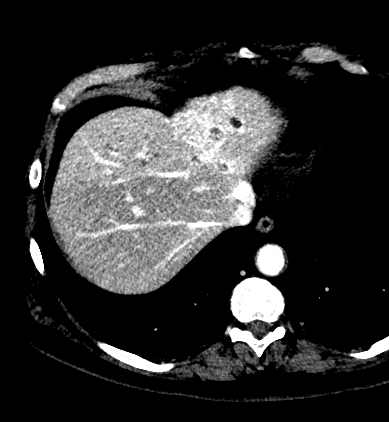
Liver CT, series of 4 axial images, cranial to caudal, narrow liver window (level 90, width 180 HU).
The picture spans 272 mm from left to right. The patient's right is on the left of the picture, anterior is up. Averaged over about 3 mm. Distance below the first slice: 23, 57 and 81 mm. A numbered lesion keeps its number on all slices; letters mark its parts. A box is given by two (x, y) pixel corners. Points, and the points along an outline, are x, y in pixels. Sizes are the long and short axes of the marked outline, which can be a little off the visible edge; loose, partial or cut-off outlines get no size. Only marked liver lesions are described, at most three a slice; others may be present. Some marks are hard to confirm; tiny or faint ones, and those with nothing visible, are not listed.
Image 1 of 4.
(1) This slice shows a hypoattenuating focal lesion in the left hepatic lobe, about 0.8 x 0.6 cm. It is too small to characterize. Position: (231, 118)-(240, 127).
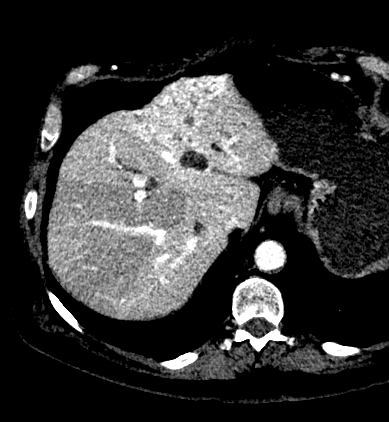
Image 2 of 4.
(2) A hypoattenuating focal lesion is seen in the liver; it measures about 2.0 x 1.2 cm on this slice. It measures about 35 HU against about 130 HU in the liver around it. It is well defined. It lies within (180, 150)-(207, 169).
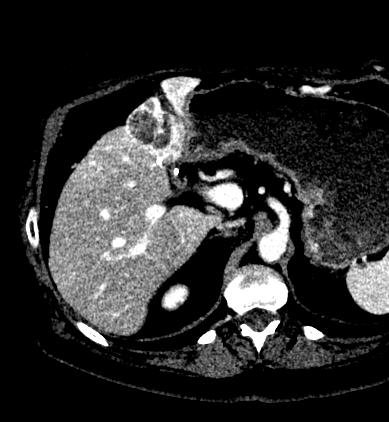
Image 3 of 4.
(3) Hypoattenuating mass lesion in the liver, subcapsular, about 3.3 x 2.8 cm. Its attenuation is about 70 HU; the adjacent liver is about 125 HU. Its attenuation is heterogeneous, from about 40 to 150 HU. Its bounding box is (129, 102)-(172, 148).
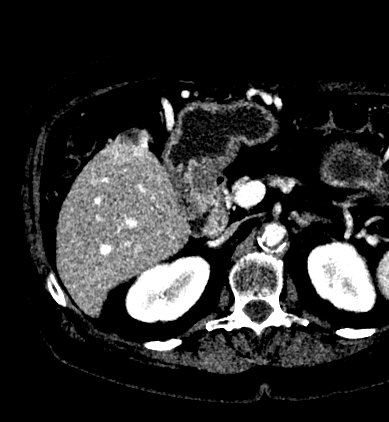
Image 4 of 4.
(4) This slice shows a hypoattenuating focal lesion in the right lobe, anteriorly, subcapsular. It is hypoattenuating to the liver parenchyma by about 70 HU (50 versus 120 HU). Position: (132, 137).
IMPRESSION: These slices show four marked liver lesions in both lobes.